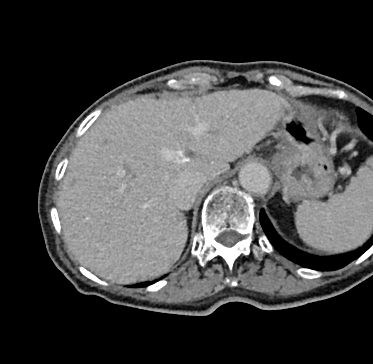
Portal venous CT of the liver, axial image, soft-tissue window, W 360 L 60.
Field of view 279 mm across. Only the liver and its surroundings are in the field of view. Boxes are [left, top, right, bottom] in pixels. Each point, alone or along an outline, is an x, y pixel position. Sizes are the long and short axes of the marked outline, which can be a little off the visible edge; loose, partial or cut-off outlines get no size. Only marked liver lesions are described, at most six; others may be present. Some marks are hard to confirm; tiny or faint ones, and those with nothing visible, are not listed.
FINDINGS: This slice shows a hypoattenuating focal lesion in the right liver lobe, about 0.5 cm. At this size it is too small to characterize. It lies within [102, 139, 107, 144].
Impression: Hypoattenuating focal lesion in the right liver lobe, up to 5 mm here.